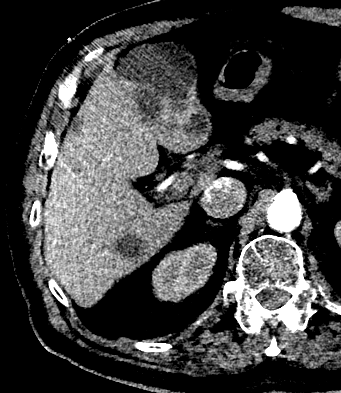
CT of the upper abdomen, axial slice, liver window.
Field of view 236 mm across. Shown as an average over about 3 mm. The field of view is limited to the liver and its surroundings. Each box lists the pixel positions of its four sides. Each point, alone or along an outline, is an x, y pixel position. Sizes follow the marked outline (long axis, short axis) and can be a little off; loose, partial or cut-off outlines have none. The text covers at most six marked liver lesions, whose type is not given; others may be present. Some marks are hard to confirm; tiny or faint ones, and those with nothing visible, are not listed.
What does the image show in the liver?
This slice shows at least four marked areas, which belong to at least three liver lesions. (1a) Lobulated hypoattenuating part, 55 by 54 mm overall, in the liver, within left=120, top=43, right=196, bottom=114. (2) Hypoattenuating lesion, in the right lobe, at (130, 246). This slice passes near its upper end. (1b) Hypoattenuating part, 19 by 16 mm, in the liver, abutting the liver capsule, within left=184, top=111, right=209, bottom=134. (3) Hypoattenuating focal lesion, 8 mm, in the right liver lobe, anteriorly, within left=70, top=121, right=79, bottom=132.
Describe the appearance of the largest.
Part 1a is hypoattenuating to the liver parenchyma by about 40 HU (5 versus 45 HU). It may consist of adjoining lesions.